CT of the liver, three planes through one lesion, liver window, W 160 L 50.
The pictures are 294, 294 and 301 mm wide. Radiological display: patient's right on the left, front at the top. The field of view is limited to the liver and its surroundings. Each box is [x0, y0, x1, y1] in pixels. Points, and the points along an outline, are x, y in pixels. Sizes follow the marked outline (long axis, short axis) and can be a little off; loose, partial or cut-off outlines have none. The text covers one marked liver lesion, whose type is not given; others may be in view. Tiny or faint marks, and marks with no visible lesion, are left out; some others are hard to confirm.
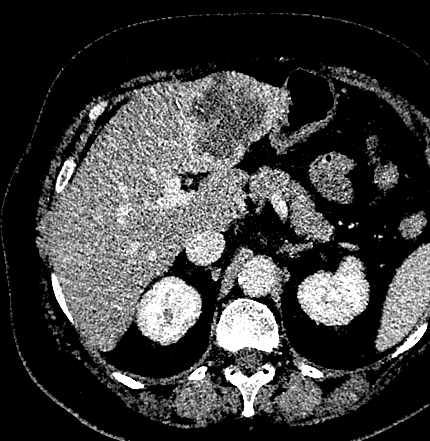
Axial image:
This slice shows a hypoattenuating mass lesion in the left lobe, about 60 x 49 mm. Its attenuation is about 30 HU; the adjacent liver is about 70 HU. Outline: 218,74 230,74 247,80 250,83 251,92 264,104 265,112 259,130 249,142 239,146 232,155 215,159 206,154 199,153 197,149 197,131 200,124 196,117 191,113 191,107 194,99 202,93 211,83 213,77.
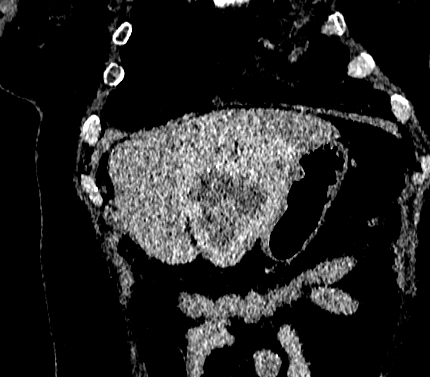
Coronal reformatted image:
54 x 48 mm. Its outline runs through 212,168 247,177 261,187 265,200 263,213 257,217 250,218 246,226 234,239 223,246 212,245 204,235 197,223 200,206 191,195 196,178 201,174 207,173.
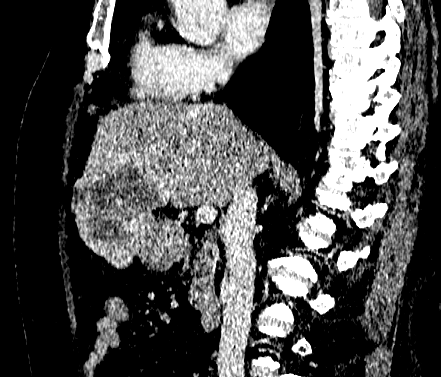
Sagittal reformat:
60 x 46 mm. Its outline runs through 123,164 132,164 143,171 145,179 157,189 158,204 146,216 138,217 131,224 128,237 120,245 108,246 103,243 94,243 90,239 87,228 83,223 80,209 74,202 75,190 90,180 97,171 113,171.
IMPRESSION: The lesion spans 54 mm transverse, 59 mm anteroposterior and 58 mm craniocaudal, volume about 68 mL.